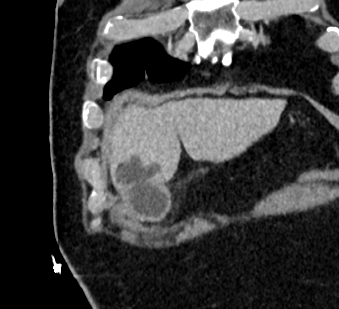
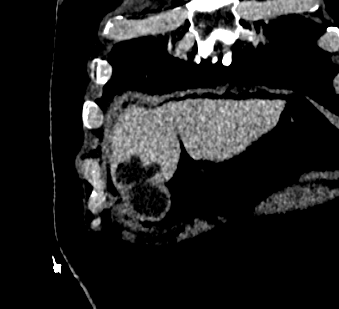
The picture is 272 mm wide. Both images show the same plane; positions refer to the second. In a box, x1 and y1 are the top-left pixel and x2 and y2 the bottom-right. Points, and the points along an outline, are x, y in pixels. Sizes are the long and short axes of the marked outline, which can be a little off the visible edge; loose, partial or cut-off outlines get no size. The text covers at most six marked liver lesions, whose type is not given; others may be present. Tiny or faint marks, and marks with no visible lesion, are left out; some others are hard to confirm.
Liver CT, portal venous phase, coronal reformatted image, soft-tissue window, then liver window.
There is a lobulated hypoattenuating lesion in the liver, measuring about 36 by 27 mm overall. It is hypoattenuating to the liver parenchyma by about 85 HU (15 versus 100 HU). It could be a cluster of lesions or two adjacent lesions that have merged. Its outline runs through 131,154 137,154 139,156 143,167 149,163 158,164 156,175 151,176 150,180 147,181 147,185 142,186 121,185 117,181 117,178 115,176 115,169 119,164 126,163 128,161 127,160 128,157 130,157.